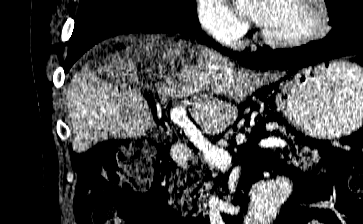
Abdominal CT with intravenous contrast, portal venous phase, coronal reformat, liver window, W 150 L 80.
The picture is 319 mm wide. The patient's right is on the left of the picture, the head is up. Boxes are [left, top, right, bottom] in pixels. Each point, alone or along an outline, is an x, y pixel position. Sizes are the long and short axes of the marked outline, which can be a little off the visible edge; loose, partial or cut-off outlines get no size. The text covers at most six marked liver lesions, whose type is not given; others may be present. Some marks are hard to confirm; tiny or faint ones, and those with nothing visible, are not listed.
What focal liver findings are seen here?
This plane shows a large poorly enhancing, hypoattenuating lesion mainly in the right lobe, abutting the liver capsule.
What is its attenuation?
It is hypoattenuating to the liver parenchyma by about 40 HU (50 versus 90 HU).
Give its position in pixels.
Position: (146, 61).